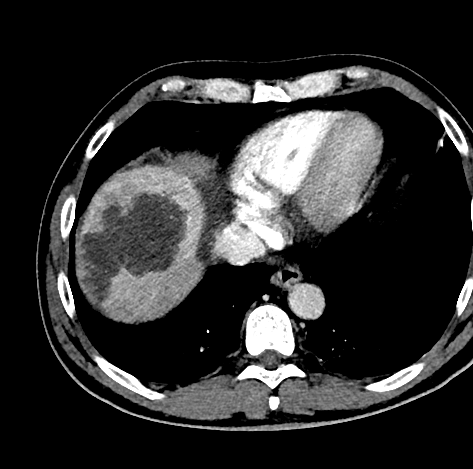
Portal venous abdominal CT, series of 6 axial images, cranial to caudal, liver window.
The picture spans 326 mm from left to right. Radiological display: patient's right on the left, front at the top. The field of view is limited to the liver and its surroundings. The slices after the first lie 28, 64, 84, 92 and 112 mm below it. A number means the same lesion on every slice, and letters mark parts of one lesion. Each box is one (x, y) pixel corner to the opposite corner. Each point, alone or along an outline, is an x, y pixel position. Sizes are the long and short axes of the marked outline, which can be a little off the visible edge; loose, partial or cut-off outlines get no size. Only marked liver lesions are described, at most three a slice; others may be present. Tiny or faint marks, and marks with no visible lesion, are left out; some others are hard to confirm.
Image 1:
(1) There is a lobulated hypoattenuating lesion in the right liver lobe, measuring about 89 x 61 mm overall. It measures about 20 HU against about 80 HU in the liver around it. Its outline is notched, as when neighboring lesions touch. It lies within (80, 193) to (186, 301).
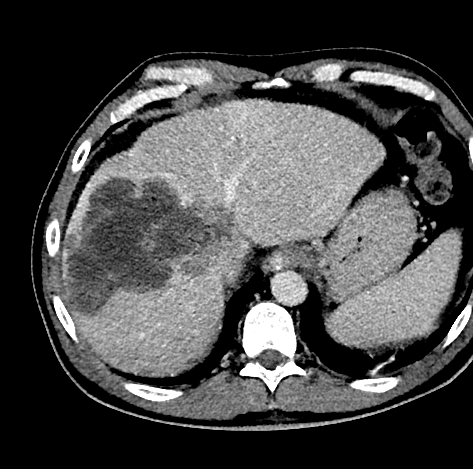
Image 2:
(1) There is a hypoattenuating mass lesion mostly in the right hepatic lobe, measuring about 128 x 83 mm. Its attenuation is about 30 HU; the adjacent liver is about 85 HU. Position: (67, 178) to (233, 315).
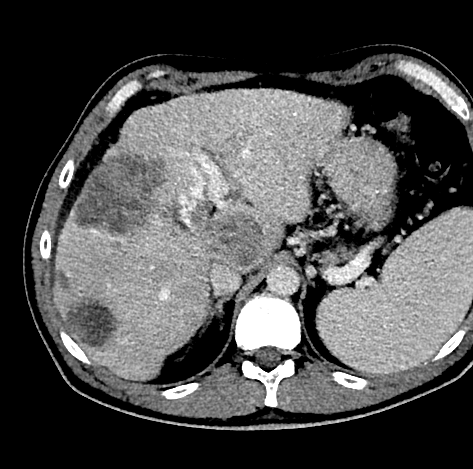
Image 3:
This slice shows four marked areas, which belong to three liver lesions. (1a) 73 x 51 mm poorly enhancing, hypoattenuating part mainly in the right lobe, within (75, 152) to (164, 234). (1b) Lobulated hypoattenuating part in the liver, 56 x 37 mm overall, within (192, 207) to (267, 267). (2) Hypoattenuating mass, 37 x 30 mm, in the right liver lobe, within (66, 299) to (115, 347). Part 1a measures about 50 HU against about 85 HU in the liver around it.
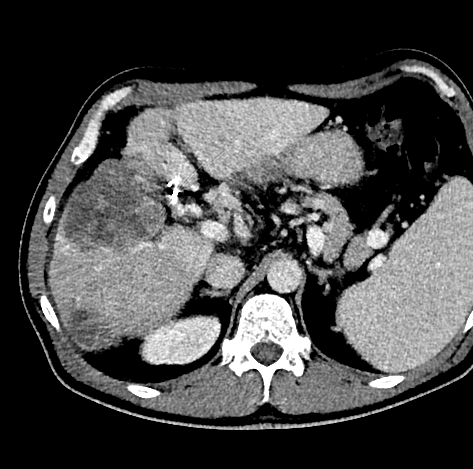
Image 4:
This slice shows two marked liver lesions. (1) Hypoattenuating, poorly enhancing lesion, 76 x 61 mm, in the right liver lobe, subcapsular, within (62, 157) to (161, 250). (2) 32 x 25 mm ovoid hypoattenuating, poorly enhancing mass lesion in the right liver lobe, within (67, 308) to (110, 345). Lesion 1 measures about 45 HU against about 85 HU in the liver around it.
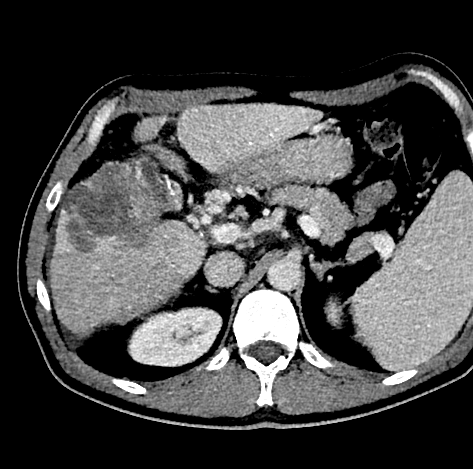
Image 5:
(1) This slice shows a large hypoattenuating, poorly enhancing mass lesion in the right hepatic lobe, subcapsular. It measures about 45 HU against about 80 HU in the liver around it. It lies at (114, 203).
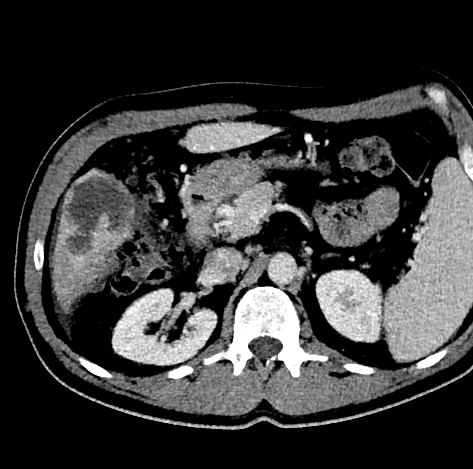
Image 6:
(1) There is a hypoattenuating mass in the right hepatic lobe. It is larger on the slices above. It measures about 30 HU against about 75 HU in the liver around it. Location on the image: (95, 204).
Summary: Marked liver lesions in the right lobe; areas that are separate on one slice join above or below it.